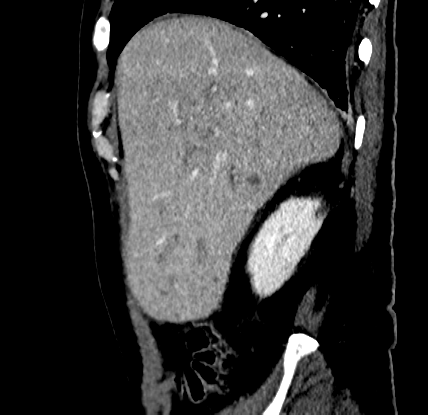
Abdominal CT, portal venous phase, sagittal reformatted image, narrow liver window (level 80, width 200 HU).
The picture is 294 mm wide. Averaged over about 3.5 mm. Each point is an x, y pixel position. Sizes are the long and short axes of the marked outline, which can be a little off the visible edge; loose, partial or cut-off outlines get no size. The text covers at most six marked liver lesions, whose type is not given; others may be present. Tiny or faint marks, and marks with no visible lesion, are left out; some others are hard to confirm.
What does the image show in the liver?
This plane shows a hypoattenuating focal lesion in the right lobe, about 8 mm. It is too small to characterize.
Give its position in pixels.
Position: (254, 180).